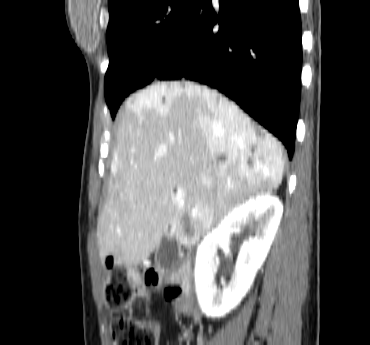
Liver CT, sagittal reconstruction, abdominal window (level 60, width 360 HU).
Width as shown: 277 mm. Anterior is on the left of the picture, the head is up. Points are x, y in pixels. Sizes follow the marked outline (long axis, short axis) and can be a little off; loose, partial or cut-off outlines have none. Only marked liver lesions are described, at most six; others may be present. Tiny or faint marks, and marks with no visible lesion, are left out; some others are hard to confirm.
On this image: This plane shows at least five marked areas, which belong to at least four liver lesions. (1) Hypoattenuating lesion, in the right hepatic lobe, at (189, 228). Only its margin lies in this plane. (2a) Hypoattenuating part in the right lobe, at (220, 156). (2b) Hypoattenuating part, 0.8 x 0.6 cm, in the right liver lobe, at (249, 160). (3) 0.7 x 0.5 cm hypoattenuating lesion in the right liver lobe, at (164, 98). (4) Hypoattenuating lesion, in the right hepatic lobe, at (252, 149). This plane passes near its edge. At this size, lesion 3 is too small to characterize. Lesion 1 measures about 85 HU against about 155 HU in the liver around it. Its margin is well defined.
Conclusion: Multiple liver lesions in the right lobe. All are hypoattenuating to the liver.